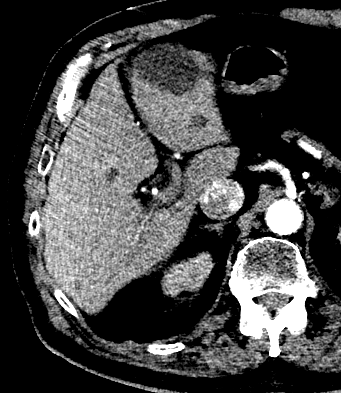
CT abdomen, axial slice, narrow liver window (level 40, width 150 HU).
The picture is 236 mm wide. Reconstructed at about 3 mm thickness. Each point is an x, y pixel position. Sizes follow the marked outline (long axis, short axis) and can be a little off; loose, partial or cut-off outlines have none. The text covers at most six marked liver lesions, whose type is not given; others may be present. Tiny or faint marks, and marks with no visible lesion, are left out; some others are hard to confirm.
- Findings: This slice shows three marked areas, which belong to two liver lesions. (1a) Hypoattenuating part, 54 by 35 mm, in the liver, at (173, 67). (1b) 11 by 9 mm round hypoattenuating part in the liver, at (198, 121). (2) Hypoattenuating lesion, 9 by 7 mm, in the right liver lobe, at (112, 173).
- Appearance: Part 1a's attenuation is about 0 HU; the adjacent liver is about 45 HU.
- Impression: Multiple liver lesions, up to 5.4 cm here. All are hypoattenuating to the liver.